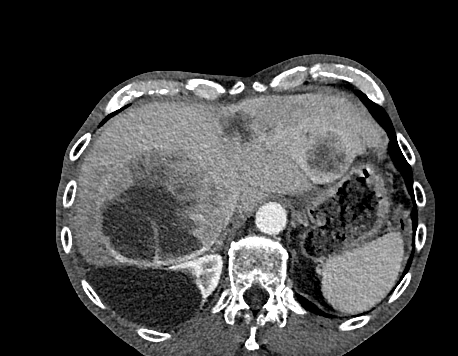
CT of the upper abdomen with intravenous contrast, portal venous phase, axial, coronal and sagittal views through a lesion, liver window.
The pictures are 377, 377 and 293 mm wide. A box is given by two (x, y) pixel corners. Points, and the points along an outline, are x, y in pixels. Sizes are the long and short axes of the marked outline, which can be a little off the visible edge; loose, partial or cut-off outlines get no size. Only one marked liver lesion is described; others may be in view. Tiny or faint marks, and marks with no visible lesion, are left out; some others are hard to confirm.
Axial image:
There is a round hypoattenuating, poorly enhancing mass lesion in the left liver lobe, measuring about 31 x 26 mm. It measures about 55 HU against about 95 HU in the liver around it. Its edge follows (237, 111) (241, 111) (247, 114) (252, 121) (251, 137) (248, 141) (242, 143) (229, 140) (226, 138) (223, 135) (222, 127) (219, 122) (219, 119) (222, 116) (229, 115).
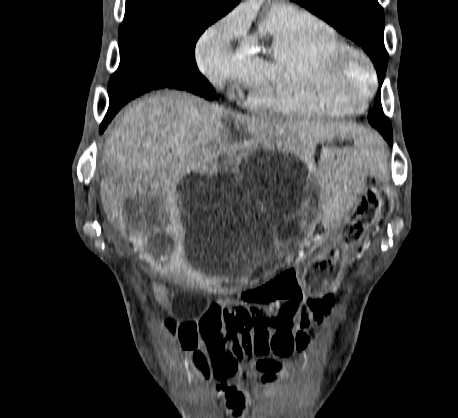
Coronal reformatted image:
Location on the image: (234, 130).
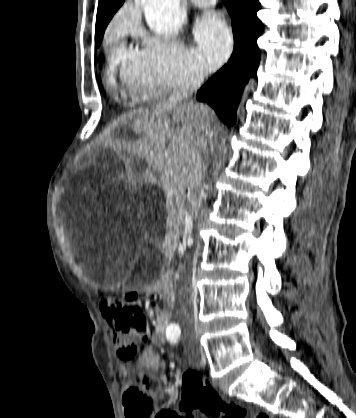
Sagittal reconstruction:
Position: (130, 129).
Impression: Round hypoattenuating, poorly enhancing mass lesion in the left liver lobe.